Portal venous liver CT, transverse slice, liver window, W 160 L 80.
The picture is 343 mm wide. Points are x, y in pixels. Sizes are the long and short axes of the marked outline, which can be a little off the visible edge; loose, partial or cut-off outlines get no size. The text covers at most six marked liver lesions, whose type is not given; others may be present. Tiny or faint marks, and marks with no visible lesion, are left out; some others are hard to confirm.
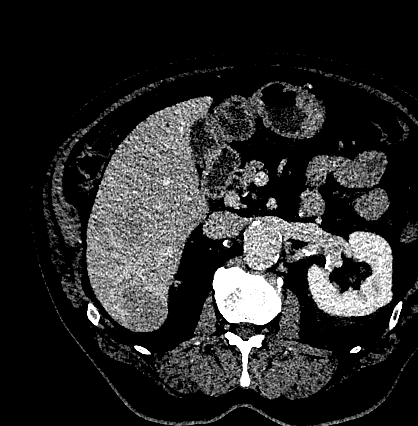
Description: This slice shows three marked areas, which belong to two liver lesions. (1a) Faintly hypoattenuating part, in the right lobe, posteriorly, at (140, 306). It is larger on the slices above. (1b) Slightly hypoattenuating part in the right lobe, at (130, 221). It is larger on the slices above. (2) Hypoattenuating lesion in the right hepatic lobe, at (97, 224). Part 1a's attenuation is about 75 HU; the adjacent liver is about 90 HU.
Impression: Multiple liver lesions in the right lobe. All are hypoattenuating to the liver.